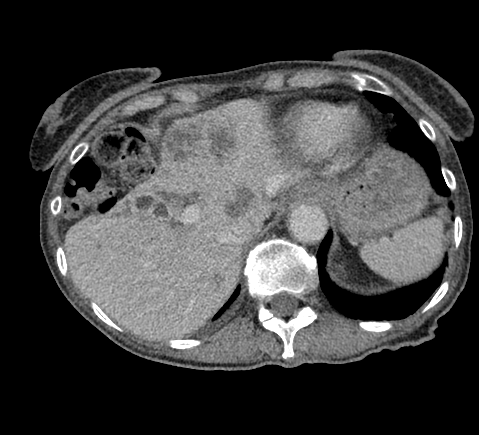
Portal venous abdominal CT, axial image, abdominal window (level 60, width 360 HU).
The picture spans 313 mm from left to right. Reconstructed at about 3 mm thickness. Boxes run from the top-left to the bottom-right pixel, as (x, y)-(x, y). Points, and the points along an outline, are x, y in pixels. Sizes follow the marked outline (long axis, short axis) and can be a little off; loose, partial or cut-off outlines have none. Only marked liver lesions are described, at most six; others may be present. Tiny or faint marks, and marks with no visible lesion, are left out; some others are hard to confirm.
Findings: Three focal liver lesions are marked on this slice. (1) Hypoattenuating mass in the liver, at (186, 142). (2) Hypoattenuating, poorly enhancing lesion, 2.4 x 1.8 cm, in the liver, outline (241, 186) (248, 188) (256, 195) (257, 203) (253, 208) (244, 214) (236, 218) (232, 218) (228, 216) (224, 210) (224, 199) (229, 192) (236, 187). (3) Rounded hypoattenuating focal lesion, in the right liver lobe, toward the back, at (216, 279). It is larger on the slices below. Lesion 1 is hypoattenuating to the liver parenchyma by about 35 HU (60 versus 95 HU). It is partially enhancing, ranging from about 25 to 95 HU.
Summary: Three liver lesions on this slice. All are hypoattenuating to the liver.